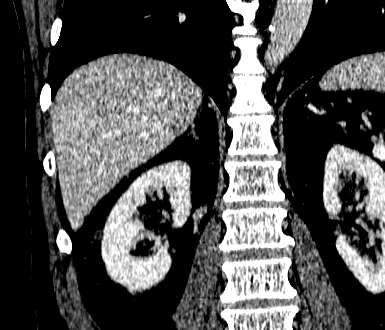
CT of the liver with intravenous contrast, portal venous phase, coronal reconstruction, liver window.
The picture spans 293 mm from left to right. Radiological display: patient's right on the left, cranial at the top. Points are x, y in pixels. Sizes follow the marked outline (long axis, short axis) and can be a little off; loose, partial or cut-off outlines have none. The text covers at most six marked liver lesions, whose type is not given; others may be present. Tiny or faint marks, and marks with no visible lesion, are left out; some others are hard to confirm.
Description: There is a hypoattenuating lesion in the right liver lobe. It measures about 85 HU against about 110 HU in the liver around it. Location on the image: (177, 126).
Summary: Hypoattenuating lesion in the right liver lobe on this plane.